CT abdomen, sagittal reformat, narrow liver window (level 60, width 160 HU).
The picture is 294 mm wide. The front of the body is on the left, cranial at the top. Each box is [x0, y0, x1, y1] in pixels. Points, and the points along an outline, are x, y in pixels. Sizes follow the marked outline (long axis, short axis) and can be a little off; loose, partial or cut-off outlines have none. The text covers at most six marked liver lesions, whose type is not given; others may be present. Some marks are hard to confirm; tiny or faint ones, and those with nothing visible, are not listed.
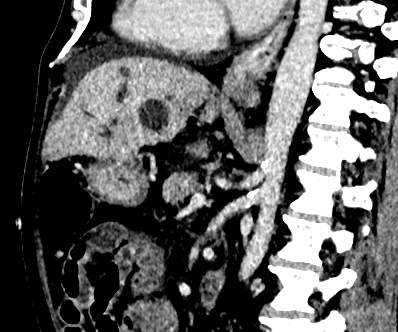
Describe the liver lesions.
Two marked liver lesions are seen on this plane. (1) 25 by 22 mm round hypoattenuating focal lesion in the left lobe, outline 148,99 160,100 165,104 167,108 167,122 164,128 161,130 147,129 140,120 140,107. (2) Hypoattenuating focal lesion, 9 mm, in the left liver lobe, outline 121,66 126,66 130,70 128,76 121,75 119,72.
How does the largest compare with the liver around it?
Lesion 1 measures about 10 HU against about 80 HU in the liver around it. Its margin is well defined.